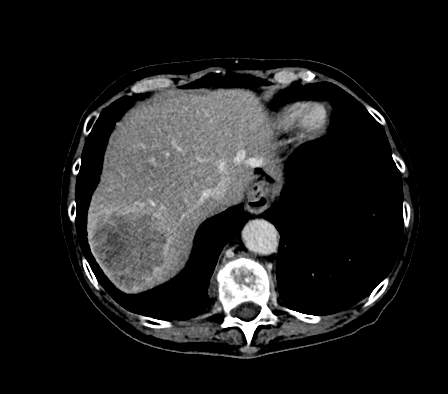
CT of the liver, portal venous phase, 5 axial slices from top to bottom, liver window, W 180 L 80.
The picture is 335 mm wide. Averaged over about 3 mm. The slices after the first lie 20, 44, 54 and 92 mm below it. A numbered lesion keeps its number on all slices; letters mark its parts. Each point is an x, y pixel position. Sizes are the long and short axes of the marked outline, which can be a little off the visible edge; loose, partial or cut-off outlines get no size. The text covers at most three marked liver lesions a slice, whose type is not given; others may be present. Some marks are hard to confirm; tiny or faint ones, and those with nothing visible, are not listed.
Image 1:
(1) Round hypoattenuating mass in the right liver lobe, subcapsular, about 57 x 56 mm. Its attenuation is about 65 HU; the adjacent liver is about 90 HU.
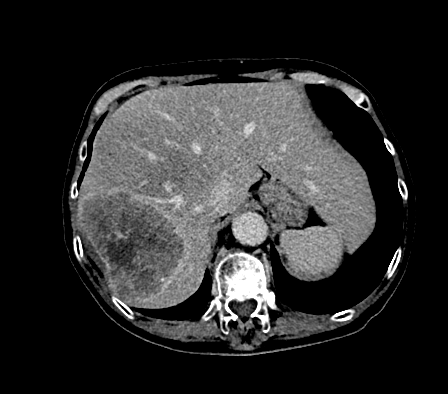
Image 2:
(1) There is a poorly enhancing, hypoattenuating lesion in the right hepatic lobe, measuring about 87 x 62 mm. It is hypoattenuating to the liver parenchyma by about 30 HU (55 versus 85 HU).
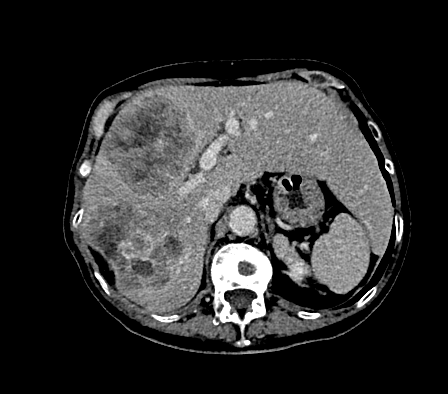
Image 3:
Two focal liver lesions are marked on this slice. (2) Hypoattenuating mass, 76 x 61 mm, in the liver, at (149, 148). (1) Hypoattenuating mass, 77 x 54 mm, in the right liver lobe, at (142, 254). Lesion 2 measures about 65 HU against about 85 HU in the liver around it.
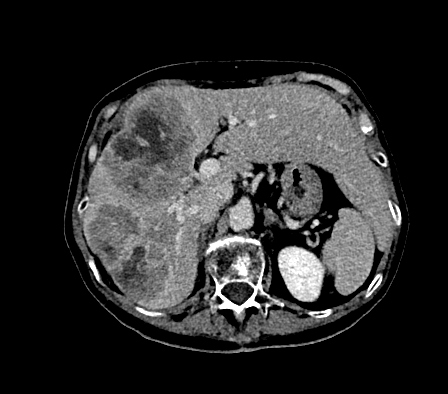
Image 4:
Two marked liver lesions are seen on this slice. (2) Hypoattenuating lesion, 83 x 66 mm, in the liver, at (149, 159). (1) Lobulated hypoattenuating lesion, 79 x 41 mm overall, in the right liver lobe, at (144, 271). Lesion 2 measures about 60 HU against about 90 HU in the liver around it. It is partially enhancing, ranging from about 25 to 80 HU.
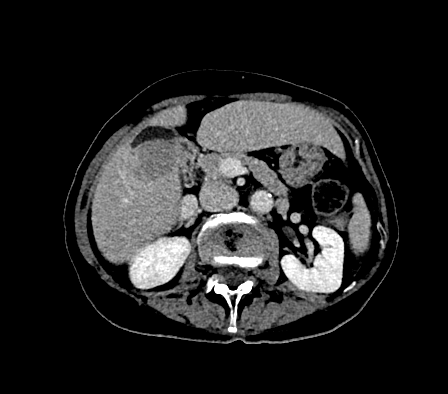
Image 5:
(2) A slightly hypoattenuating mass is seen in the liver. It is larger on the slices above. It is hypoattenuating to the liver parenchyma by about 15 HU (75 versus 90 HU). Location on the image: (158, 159).
Summary: Two liver lesions are marked in the scan. The largest spans 79 mm transverse, 83 mm anteroposterior and 93 mm craniocaudal, volume about 230 mL. Together the marked lesions hold about 390 mL.